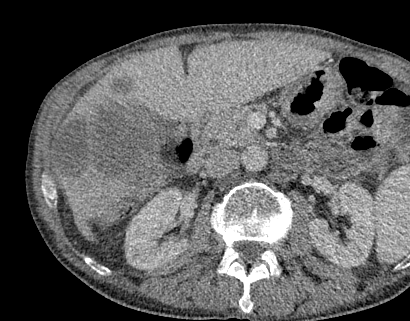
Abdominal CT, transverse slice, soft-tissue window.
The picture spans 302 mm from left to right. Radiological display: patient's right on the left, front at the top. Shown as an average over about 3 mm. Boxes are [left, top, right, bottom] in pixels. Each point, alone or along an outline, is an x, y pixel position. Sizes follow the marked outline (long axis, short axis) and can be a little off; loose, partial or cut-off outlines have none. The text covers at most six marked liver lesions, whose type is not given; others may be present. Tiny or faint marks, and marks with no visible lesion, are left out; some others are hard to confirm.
{"findings": "Two marked liver lesions are seen on this slice. (1) Large hypoattenuating mass in the right hepatic lobe, at (122, 142). (2) 17 by 14 mm hypoattenuating lesion in the right hepatic lobe, toward the front, outline 123,76 129,77 133,83 131,90 126,94 117,93 113,91 111,87 113,79.", "appearance": "Lesion 1 measures about 35 HU against about 75 HU in the liver around it.", "impression": "Multiple liver lesions in the right lobe."}